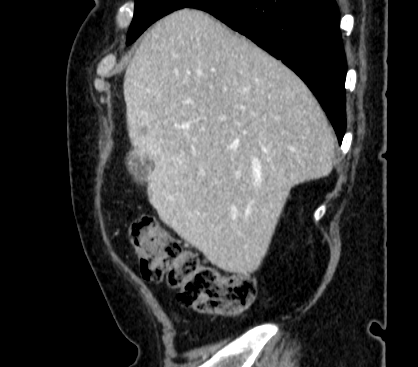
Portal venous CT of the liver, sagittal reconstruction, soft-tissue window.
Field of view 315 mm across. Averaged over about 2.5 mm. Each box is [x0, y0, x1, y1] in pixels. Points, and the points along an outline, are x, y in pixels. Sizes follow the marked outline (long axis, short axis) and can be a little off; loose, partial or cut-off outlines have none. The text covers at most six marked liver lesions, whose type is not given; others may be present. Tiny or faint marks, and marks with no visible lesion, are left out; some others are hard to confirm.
Two focal liver lesions are marked on this plane. (1) 21 by 19 mm rounded hypoattenuating focal lesion in the right hepatic lobe, toward the front, abutting the liver capsule, within [129, 153, 154, 179]. (2) 6 mm hypoattenuating lesion in the right lobe, toward the front, within [140, 127, 146, 133]. Lesion 2 is too small to characterize. Lesion 1 is hypoattenuating to the liver parenchyma by about 80 HU (50 versus 130 HU). It is partially enhancing, ranging from about 30 to 90 HU.